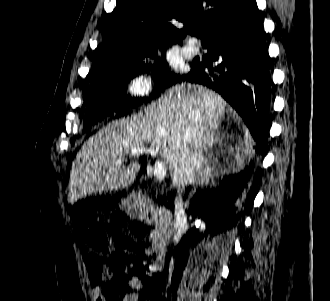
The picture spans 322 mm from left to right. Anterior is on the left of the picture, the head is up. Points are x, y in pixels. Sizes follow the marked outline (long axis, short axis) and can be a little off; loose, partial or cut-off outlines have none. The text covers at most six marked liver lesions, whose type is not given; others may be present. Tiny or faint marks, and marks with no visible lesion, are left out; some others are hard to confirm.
CT abdomen with intravenous contrast, portal venous phase, sagittal reconstruction, liver window, W 160 L 70.
There is a hypoattenuating mass lesion in the liver, abutting the liver capsule, measuring about 65 x 38 mm. It is hypoattenuating to the liver parenchyma by about 50 HU (30 versus 80 HU).